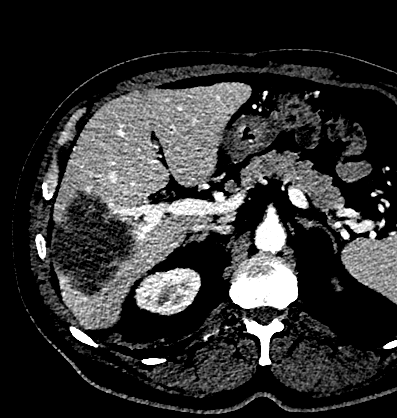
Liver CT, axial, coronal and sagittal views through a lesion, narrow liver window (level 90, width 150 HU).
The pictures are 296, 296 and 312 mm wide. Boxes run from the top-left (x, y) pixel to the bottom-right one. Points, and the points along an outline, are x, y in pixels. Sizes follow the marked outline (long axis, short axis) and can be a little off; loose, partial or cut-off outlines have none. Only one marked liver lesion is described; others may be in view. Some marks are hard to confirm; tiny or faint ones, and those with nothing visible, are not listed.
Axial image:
There is a hypoattenuating mass in the right lobe, measuring about 78 by 64 mm. It measures about 35 HU against about 100 HU in the liver around it. Location on the image: (50, 191) to (134, 294).
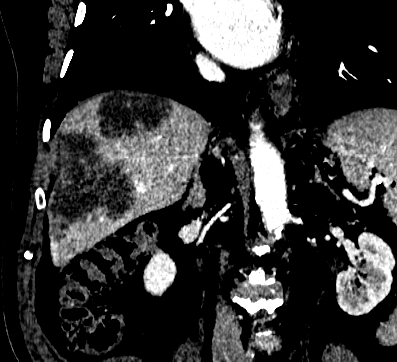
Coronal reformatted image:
83 by 63 mm overall. Its bounding box is (49, 131) to (134, 239).
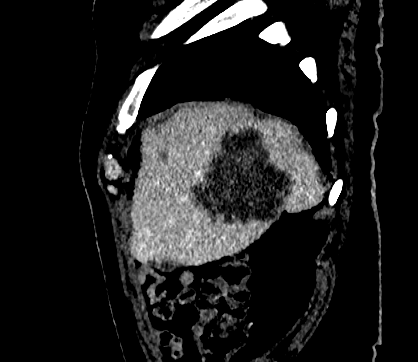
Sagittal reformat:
77 by 67 mm. Position: (191, 127) to (292, 224).
Conclusion: The lesion is 6.6 x 7.8 x 8.5 cm in extent (transverse x anteroposterior x craniocaudal), about 140 mL.